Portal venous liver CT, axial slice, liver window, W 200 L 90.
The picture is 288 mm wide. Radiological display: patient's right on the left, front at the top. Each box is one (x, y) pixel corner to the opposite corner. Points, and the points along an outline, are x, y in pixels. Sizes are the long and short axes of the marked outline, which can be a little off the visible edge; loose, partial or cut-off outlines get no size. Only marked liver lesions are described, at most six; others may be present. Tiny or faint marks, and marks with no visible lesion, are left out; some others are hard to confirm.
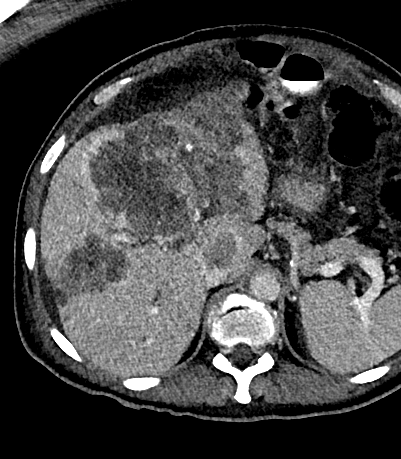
There are three marked areas on this slice; they are parts of two liver lesions. (1a) 129 by 93 mm hypoattenuating part in the liver, outline 225,92 242,98 238,113 246,130 230,147 229,159 242,170 239,187 249,202 244,212 200,208 198,235 187,240 140,235 122,212 101,208 99,192 90,178 88,159 92,152 147,117 161,121 174,108 206,94. (2) 59 by 39 mm hypoattenuating mass lesion in the right lobe, outline 89,235 97,236 123,252 127,261 124,273 119,280 109,283 102,291 80,293 70,297 65,303 61,304 57,299 55,286 55,279 58,270 72,249 79,245. (1b) Rounded hypoattenuating part, 27 by 24 mm, in the liver, outline 221,233 229,234 232,236 235,242 235,253 229,265 225,267 210,266 203,255 204,248 207,243 207,237. Part 1a's attenuation is about 60 HU; the adjacent liver is about 100 HU. It enhances only in part, measuring from about 35 to 95 HU.